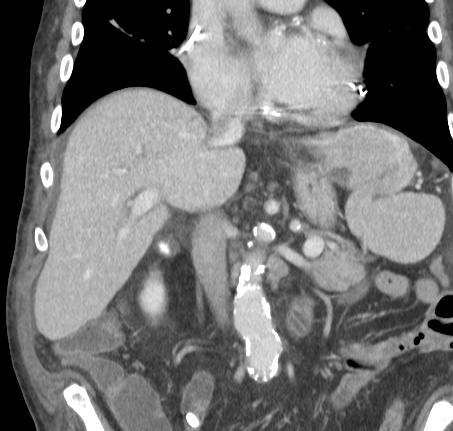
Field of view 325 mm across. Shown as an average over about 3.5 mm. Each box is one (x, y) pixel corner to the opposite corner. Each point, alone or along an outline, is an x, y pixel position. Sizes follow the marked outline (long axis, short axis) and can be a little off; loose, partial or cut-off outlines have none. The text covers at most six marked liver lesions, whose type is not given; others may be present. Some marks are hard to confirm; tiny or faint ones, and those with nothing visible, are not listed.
Liver CT, portal venous phase, coronal reconstruction, soft-tissue window.
- Findings: Mass lesion with heterogeneous contrast enhancement in the left hepatic lobe.
- Appearance: Its values run from about 50 to 125 HU. It could be a cluster of lesions or two adjacent lesions that have merged.
- Position: (368, 165).
- Impression: Mass lesion with heterogeneous contrast enhancement in the left hepatic lobe.